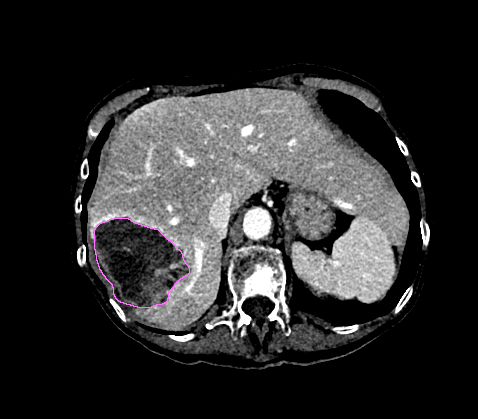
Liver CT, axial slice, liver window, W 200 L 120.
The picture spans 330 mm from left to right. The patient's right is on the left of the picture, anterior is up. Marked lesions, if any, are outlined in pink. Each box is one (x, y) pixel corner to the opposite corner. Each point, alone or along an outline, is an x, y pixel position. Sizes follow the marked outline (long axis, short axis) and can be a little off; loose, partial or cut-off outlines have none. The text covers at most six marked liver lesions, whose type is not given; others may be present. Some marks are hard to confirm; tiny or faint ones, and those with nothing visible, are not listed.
- Findings: This slice shows a hypoattenuating lesion in the right hepatic lobe, about 7.1 x 5.5 cm.
- Appearance: Its attenuation is about 50 HU; the adjacent liver is about 140 HU. It is heterogeneous, ranging from about 25 to 100 HU. It is well defined.
- Impression: Hypoattenuating lesion in the right hepatic lobe, 7.1 cm on this slice.